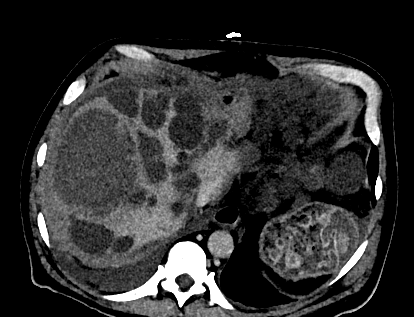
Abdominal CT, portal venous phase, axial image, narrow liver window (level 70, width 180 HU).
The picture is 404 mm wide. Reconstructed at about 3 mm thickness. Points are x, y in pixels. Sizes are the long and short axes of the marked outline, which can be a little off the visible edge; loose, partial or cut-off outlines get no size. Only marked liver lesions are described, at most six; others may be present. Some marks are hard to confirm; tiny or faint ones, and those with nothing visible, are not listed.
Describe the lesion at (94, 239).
Hypoattenuating focal lesion in the right hepatic lobe, about 67 by 32 mm. Its attenuation is about 15 HU; the adjacent liver is about 55 HU.
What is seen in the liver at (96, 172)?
Hypoattenuating lesion in the liver, about 178 by 105 mm overall. It measures about 25 HU against about 60 HU in the liver around it. It may consist of adjoining lesions.
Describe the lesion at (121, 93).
Lobulated hypoattenuating lesion mainly in the left lobe, about 76 by 37 mm overall. It measures about 15 HU against about 55 HU in the liver around it. It could be a cluster of lesions or two adjacent lesions that have merged.